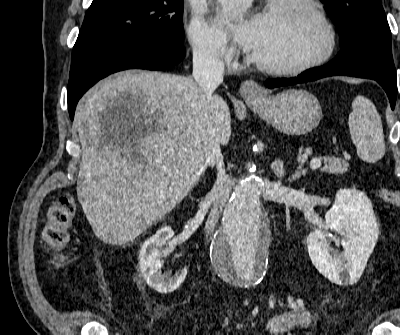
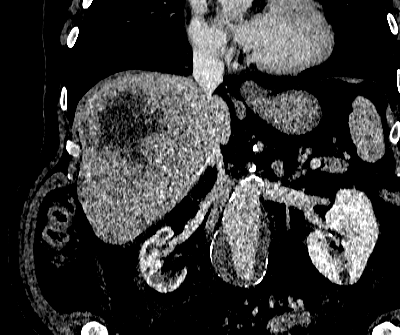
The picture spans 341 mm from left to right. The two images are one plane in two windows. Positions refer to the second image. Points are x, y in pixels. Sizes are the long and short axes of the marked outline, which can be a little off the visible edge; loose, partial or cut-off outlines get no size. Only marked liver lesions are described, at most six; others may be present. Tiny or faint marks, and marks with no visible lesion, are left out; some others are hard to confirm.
CT abdomen, portal venous phase, coronal reconstruction, shown in an abdominal window and a narrow liver window.
Large hypoattenuating lesion in the right liver lobe. It is hypoattenuating to the liver parenchyma by about 25 HU (65 versus 90 HU). It enhances only in part, measuring from about 10 to 105 HU. It could be a cluster of lesions or two adjacent lesions that have merged. Position: (123, 119).